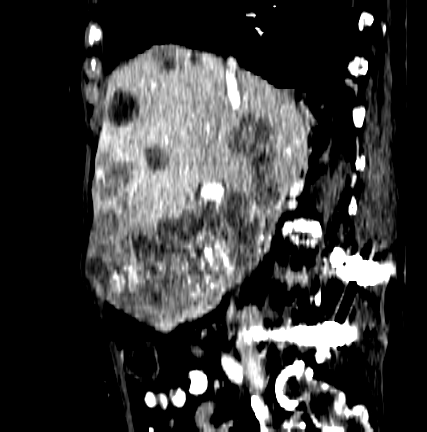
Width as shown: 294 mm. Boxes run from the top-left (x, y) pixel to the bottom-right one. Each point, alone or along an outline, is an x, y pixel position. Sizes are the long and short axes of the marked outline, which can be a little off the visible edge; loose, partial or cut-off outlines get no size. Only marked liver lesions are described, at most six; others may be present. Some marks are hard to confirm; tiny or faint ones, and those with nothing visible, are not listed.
Abdominal CT, sagittal reformat, liver window.
This plane shows six marked areas, which belong to two liver lesions. (1a) Large hypoattenuating part, in the liver, subcapsular, at (186, 262). (1b) Hypoattenuating part in the left lobe, at (111, 175). (1c) 26 by 20 mm hypoattenuating part in the left lobe, outline 113,92 130,92 131,96 136,96 138,105 137,112 135,113 135,117 132,118 132,121 125,122 125,126 113,126 113,122 110,121 109,105. (1d) Hypoattenuating part, 19 by 15 mm, in the left hepatic lobe, outline 156,48 174,48 177,57 175,69 160,69 160,65 158,64 158,61 155,60 154,56. (1e) Ovoid hypoattenuating part, 18 by 14 mm, in the left liver lobe, outline 146,148 160,148 160,152 164,153 165,157 165,165 163,166 163,169 149,169 146,160. (2) Oval hypoattenuating lesion, 10 by 7 mm, in the liver, outline 191,52 198,52 198,56 200,57 199,64 191,64. Part 1a's attenuation is about 95 HU; the adjacent liver is about 130 HU. Its attenuation is heterogeneous, from about 60 to 145 HU. Its outline is notched, as when neighboring lesions touch.